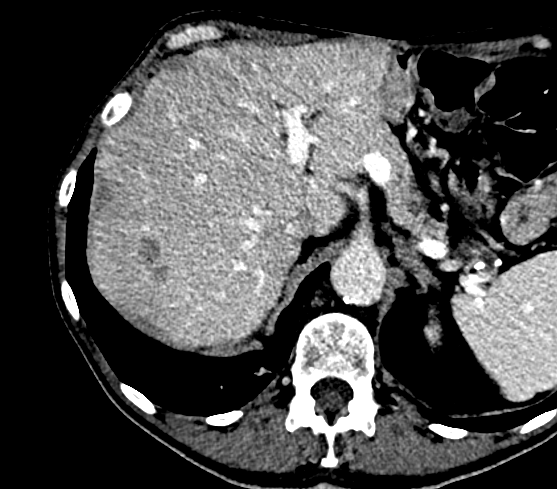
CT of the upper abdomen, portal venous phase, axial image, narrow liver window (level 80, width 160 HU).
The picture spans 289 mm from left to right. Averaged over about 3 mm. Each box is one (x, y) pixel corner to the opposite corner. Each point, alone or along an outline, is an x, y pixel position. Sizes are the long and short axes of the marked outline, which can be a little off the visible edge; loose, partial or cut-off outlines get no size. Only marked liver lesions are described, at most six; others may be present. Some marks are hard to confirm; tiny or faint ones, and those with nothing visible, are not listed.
- Findings: Hypoattenuating focal lesion in the right lobe. It is larger on the slices above.
- Appearance: It measures about 70 HU against about 100 HU in the liver around it.
- Position: (150, 252).
- Impression: Hypoattenuating focal lesion in the right lobe on this slice.